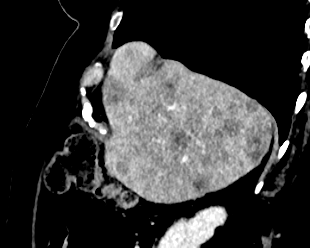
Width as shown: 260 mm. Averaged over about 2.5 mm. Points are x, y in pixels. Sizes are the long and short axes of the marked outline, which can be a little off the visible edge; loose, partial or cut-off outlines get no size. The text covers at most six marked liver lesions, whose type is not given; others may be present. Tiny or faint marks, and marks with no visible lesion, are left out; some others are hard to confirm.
CT of the liver with intravenous contrast, portal venous phase, sagittal reconstruction, narrow liver window (level 70, width 180 HU).
- Findings: This plane shows at least eight marked areas, which belong to at least five liver lesions. (1a) Hypoattenuating part, 42 x 21 mm, in the right liver lobe, posteriorly, subcapsular, at (256, 138). (1b) Slightly hypoattenuating part in the right lobe, posteriorly, at (230, 125). (1c) 22 x 20 mm round hypoattenuating part in the right liver lobe, abutting the liver capsule, at (114, 94). (2) 18 x 15 mm rounded poorly enhancing, hypoattenuating lesion in the right liver lobe, at (180, 138). (3) Hypoattenuating lesion, in the right lobe, at (168, 86). (1d) Hypoattenuating part, 13 x 11 mm, in the right lobe, posteriorly, abutting the liver capsule, at (250, 107).
- Appearance: Part 1a is hypoattenuating to the liver parenchyma by about 20 HU (75 versus 95 HU).
- Impression: Multiple liver lesions in the right lobe. All are hypoattenuating to the liver.